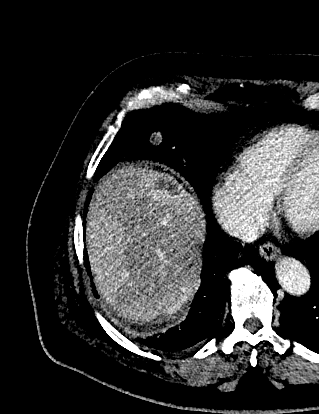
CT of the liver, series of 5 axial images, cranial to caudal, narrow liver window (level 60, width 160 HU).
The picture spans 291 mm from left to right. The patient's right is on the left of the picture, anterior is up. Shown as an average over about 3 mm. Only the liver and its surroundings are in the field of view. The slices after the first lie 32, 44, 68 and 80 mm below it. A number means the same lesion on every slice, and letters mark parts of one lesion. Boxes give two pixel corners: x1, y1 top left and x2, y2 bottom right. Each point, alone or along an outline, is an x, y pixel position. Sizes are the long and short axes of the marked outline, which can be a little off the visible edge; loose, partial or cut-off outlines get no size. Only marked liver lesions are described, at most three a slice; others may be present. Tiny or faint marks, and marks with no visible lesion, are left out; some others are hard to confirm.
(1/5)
(1) An ovoid hypoattenuating lesion is seen in the liver. This slice passes near its upper end. It measures about 40 HU against about 75 HU in the liver around it. Position: (165, 183).
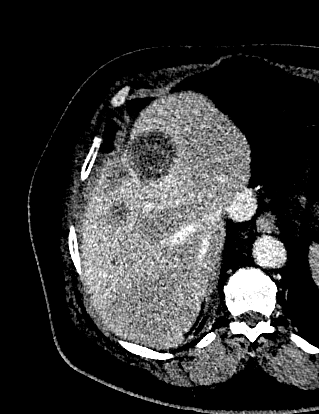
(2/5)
This slice shows two marked areas that join into one lesion outside it. (1a) Hypoattenuating part mostly in the right hepatic lobe, 72 x 45 mm overall, within x1=106 y1=130 x2=176 y2=187. (1b) Round hypoattenuating part, 20 x 18 mm, in the right lobe, within x1=109 y1=203 x2=129 y2=223. Part 1a's attenuation is about 25 HU; the adjacent liver is about 75 HU. It could be a cluster of lesions or two adjacent lesions that have merged.
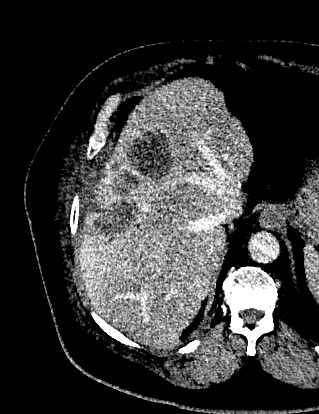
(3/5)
(1) Hypoattenuating lesion mostly in the right hepatic lobe, about 107 x 44 mm overall. It measures about 35 HU against about 75 HU in the liver around it. It may consist of adjoining lesions. Outline: 146,132 157,132 166,137 173,166 159,179 141,176 125,196 135,204 135,220 123,232 104,234 95,227 94,221 103,209 121,198 112,188 111,167 115,165 137,175 128,152 133,140.
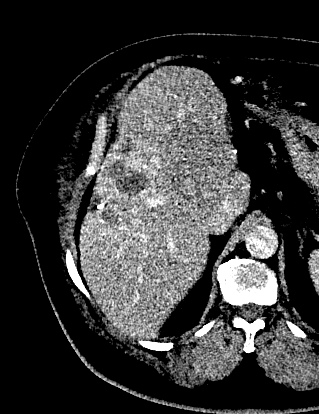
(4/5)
One marked liver lesion appears as at least three separate parts on this slice. (1a) Ovoid hypoattenuating part, 38 x 23 mm, in the right lobe, within x1=107 y1=161 x2=147 y2=195. (1b) 19 x 13 mm oval hypoattenuating part in the right liver lobe, within x1=102 y1=209 x2=119 y2=225. (1c) Hypoattenuating part, in the right liver lobe, at (126, 149). Part 1a is hypoattenuating to the liver parenchyma by about 45 HU (40 versus 85 HU).
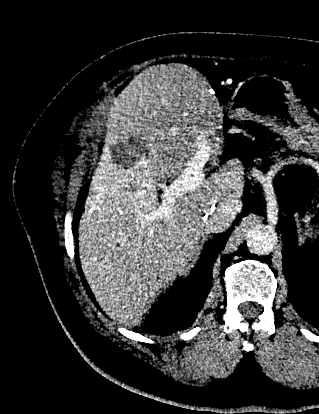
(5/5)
One marked liver lesion appears as two separate parts on this slice. (1a) Round hypoattenuating part in the right liver lobe, at (125, 154). This slice passes near its lower end. (1b) Hypoattenuating part in the right lobe, at (132, 188). This slice passes near its lower end. Part 1a is hypoattenuating to the liver parenchyma by about 45 HU (35 versus 80 HU).
IMPRESSION: Marked liver lesions in the right lobe; areas that are separate on one slice join above or below it.